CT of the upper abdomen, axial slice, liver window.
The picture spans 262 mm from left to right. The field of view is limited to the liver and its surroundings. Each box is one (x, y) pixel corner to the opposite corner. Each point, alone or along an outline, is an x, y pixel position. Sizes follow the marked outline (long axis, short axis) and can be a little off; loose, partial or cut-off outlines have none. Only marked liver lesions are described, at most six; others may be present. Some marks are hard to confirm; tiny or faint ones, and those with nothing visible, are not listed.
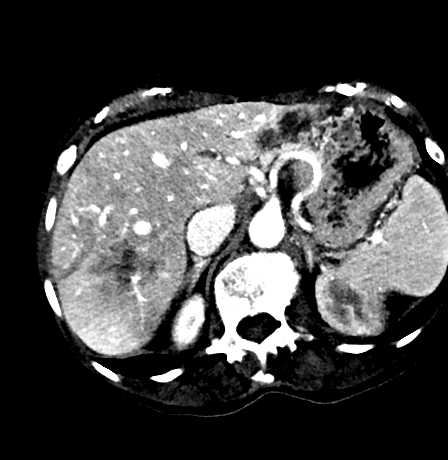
FINDINGS: This slice shows two marked liver lesions. (1) Lobulated hypoattenuating lesion in the right hepatic lobe, at (124, 265). This slice passes near its lower end. (2) 35 by 17 mm hypoattenuating mass in the left liver lobe, within (257, 110) to (310, 150). Lesion 1 is hypoattenuating to the liver parenchyma by about 40 HU (90 versus 130 HU). Its attenuation is heterogeneous, from about 60 to 115 HU. It could be a cluster of lesions or two adjacent lesions that have merged.
IMPRESSION: Multiple liver lesions in both lobes.